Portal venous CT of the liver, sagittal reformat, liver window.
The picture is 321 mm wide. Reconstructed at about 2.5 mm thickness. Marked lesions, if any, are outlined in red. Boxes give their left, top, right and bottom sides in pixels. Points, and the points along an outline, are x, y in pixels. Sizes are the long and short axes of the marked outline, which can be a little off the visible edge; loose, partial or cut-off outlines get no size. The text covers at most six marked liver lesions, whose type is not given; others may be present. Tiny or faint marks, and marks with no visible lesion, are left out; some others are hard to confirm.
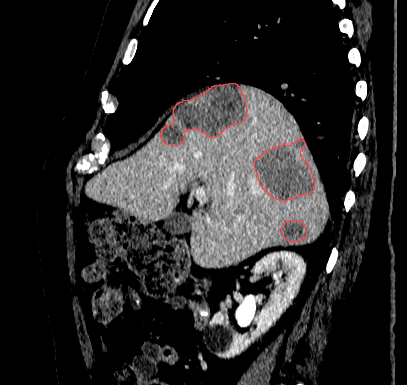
Findings: There are three marked areas on this plane; they are parts of two liver lesions. (1) Lobulated poorly enhancing, hypoattenuating mass, 73 x 35 mm overall, mostly in the right hepatic lobe, subcapsular, at (221, 106). (2a) Hypoattenuating part, 51 x 50 mm, in the right hepatic lobe, posteriorly, at (282, 172). (2b) 19 x 16 mm hypoattenuating, poorly enhancing part in the right liver lobe, toward the back, at (293, 230). Lesion 1 is hypoattenuating to the liver parenchyma by about 45 HU (55 versus 100 HU). It may consist of adjoining lesions.
Summary: Multiple liver lesions in the right lobe, up to 7.3 cm here. All are hypoattenuating to the liver.